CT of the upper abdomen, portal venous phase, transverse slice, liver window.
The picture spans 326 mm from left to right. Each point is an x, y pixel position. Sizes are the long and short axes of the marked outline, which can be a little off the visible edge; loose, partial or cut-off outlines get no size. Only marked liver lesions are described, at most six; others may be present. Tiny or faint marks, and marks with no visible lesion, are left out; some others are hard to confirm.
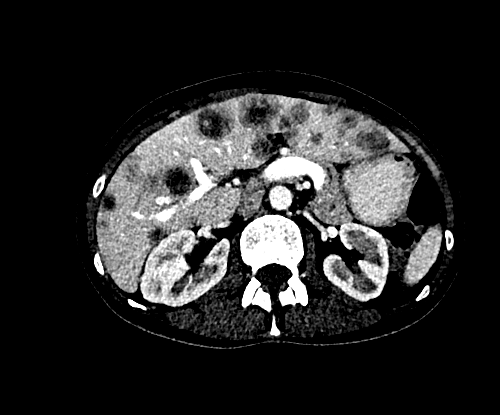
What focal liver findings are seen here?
This slice shows at least seven marked areas, which belong to at least six liver lesions. (1a) Lobulated hypoattenuating part in the liver, at (267, 116). (2) 38 x 18 mm hypoattenuating lesion mainly in the left lobe, at (372, 143). (3) Hypoattenuating mass, in the right liver lobe, at (178, 181). (1b) 24 x 20 mm hypoattenuating part in the liver, at (213, 123). (4) Round hypoattenuating lesion, 10 x 9 mm, in the right hepatic lobe, at (108, 202). (5) Hypoattenuating lesion, 8 mm, in the right liver lobe, at (157, 234).
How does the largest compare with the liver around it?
Part 1a is hypoattenuating to the liver parenchyma by about 50 HU (95 versus 145 HU). It shows heterogeneous contrast enhancement, from about 45 to 140 HU. It may consist of adjoining lesions.